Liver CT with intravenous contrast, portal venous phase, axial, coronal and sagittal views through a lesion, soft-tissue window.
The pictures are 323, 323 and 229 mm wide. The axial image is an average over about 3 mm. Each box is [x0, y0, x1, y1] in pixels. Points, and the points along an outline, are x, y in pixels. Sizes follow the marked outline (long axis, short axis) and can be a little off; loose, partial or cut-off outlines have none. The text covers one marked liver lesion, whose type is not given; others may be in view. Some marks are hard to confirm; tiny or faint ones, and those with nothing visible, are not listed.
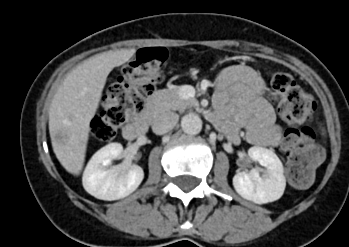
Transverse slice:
This slice shows a round hypoattenuating lesion in the right lobe, about 15 x 15 mm. Its attenuation is about 80 HU; the adjacent liver is about 110 HU. Location on the image: [54, 129, 69, 144].
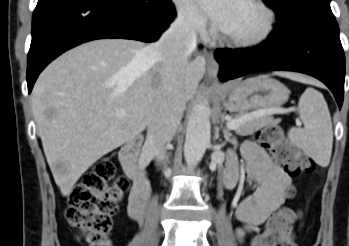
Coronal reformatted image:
17 x 14 mm. Position: [53, 161, 70, 175].
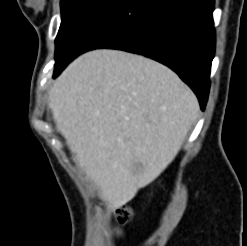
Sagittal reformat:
15 x 14 mm. It lies within [129, 161, 144, 175].
Conclusion: The lesion spans 17 mm transverse, 15 mm anteroposterior and 14 mm craniocaudal, volume about 1.7 mL.